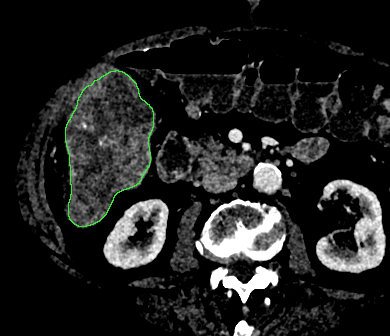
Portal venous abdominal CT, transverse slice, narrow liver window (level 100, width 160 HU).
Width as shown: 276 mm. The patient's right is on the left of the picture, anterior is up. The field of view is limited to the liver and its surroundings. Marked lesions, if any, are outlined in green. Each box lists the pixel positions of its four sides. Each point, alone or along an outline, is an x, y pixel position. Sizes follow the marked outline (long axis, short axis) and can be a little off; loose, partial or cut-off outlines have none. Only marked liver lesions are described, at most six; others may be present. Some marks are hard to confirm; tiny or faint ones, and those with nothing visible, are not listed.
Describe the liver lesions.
Mass mostly in the right hepatic lobe, about 112 x 61 mm.
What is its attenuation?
It enhances only in part, measuring from about 35 to 85 HU.